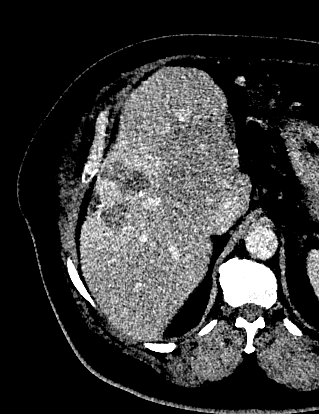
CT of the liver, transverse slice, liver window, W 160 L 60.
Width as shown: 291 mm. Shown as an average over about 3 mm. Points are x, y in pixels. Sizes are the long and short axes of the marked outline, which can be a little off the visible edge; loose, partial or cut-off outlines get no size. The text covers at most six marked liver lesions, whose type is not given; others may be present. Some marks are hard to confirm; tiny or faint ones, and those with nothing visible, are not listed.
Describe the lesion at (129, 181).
Hypoattenuating mass lesion in the right hepatic lobe, about 4.5 x 2.5 cm. It is hypoattenuating to the liver parenchyma by about 40 HU (45 versus 85 HU).
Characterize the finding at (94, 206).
Hypoattenuating lesion in the right lobe.
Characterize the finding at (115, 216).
Round hypoattenuating focal lesion in the right lobe, about 2.7 x 2.5 cm. It is hypoattenuating to the liver parenchyma by about 35 HU (50 versus 85 HU).